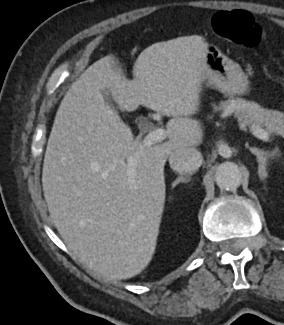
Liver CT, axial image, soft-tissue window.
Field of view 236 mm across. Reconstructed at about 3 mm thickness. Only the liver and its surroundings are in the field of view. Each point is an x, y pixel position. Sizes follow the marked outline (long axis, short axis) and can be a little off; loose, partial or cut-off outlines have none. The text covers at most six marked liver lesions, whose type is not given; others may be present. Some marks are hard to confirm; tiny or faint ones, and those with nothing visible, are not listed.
- Findings: Hypoattenuating lesion in the right liver lobe, toward the front, abutting the liver capsule. It is larger on the slices above.
- Appearance: Its attenuation is about 35 HU; the adjacent liver is about 75 HU.
- Position: (114, 66).
- Impression: Hypoattenuating lesion in the right liver lobe.